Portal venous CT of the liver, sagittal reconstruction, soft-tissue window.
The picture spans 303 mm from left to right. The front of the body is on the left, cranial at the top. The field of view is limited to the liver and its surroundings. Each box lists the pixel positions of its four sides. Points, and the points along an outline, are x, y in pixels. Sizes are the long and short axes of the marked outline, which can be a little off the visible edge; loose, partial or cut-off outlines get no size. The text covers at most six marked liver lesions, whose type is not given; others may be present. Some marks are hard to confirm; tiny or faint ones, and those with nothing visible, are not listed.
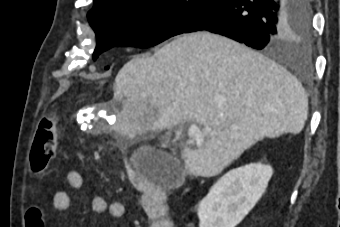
This plane shows a large lobulated heterogeneous lesion in the right hepatic lobe, subcapsular. It may consist of adjoining lesions. A markedly hyperattenuating focus of over 1000 HU lies within it at (102, 113). It lies at (139, 117).